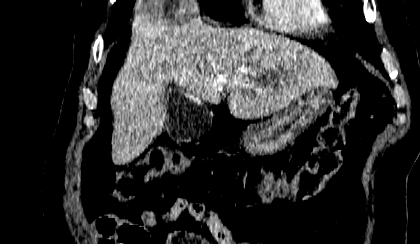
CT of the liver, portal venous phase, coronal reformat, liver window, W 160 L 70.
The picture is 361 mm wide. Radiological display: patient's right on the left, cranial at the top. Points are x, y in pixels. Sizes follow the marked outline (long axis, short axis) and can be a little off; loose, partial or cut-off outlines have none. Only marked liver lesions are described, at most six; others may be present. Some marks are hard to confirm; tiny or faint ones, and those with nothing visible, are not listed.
{"findings": "At least three marked liver lesions are seen on this plane. (1) Mass with heterogeneous enhancement, in the left lobe, at (259, 78). (2) Hypoattenuating mass lesion in the liver, at (171, 13). (3) Hypoattenuating focal lesion, in the liver, at (165, 66).", "appearance": "Lesion 1's values run from about 40 to 110 HU.", "impression": "Multiple liver lesions."}